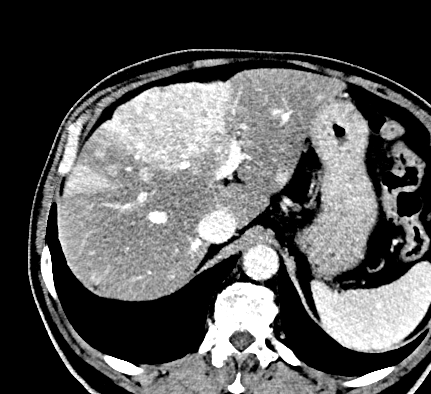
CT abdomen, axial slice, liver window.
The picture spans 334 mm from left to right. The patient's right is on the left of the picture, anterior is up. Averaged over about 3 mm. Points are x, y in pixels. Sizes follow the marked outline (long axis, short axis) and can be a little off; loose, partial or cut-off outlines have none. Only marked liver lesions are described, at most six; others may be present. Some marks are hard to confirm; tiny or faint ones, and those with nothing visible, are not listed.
At least two marked liver lesions are seen on this slice. (1) Lesion, in the liver, at (163, 131). (2) 12 by 8 mm oval hyperattenuating lesion in the left hepatic lobe, subcapsular, at (282, 178).